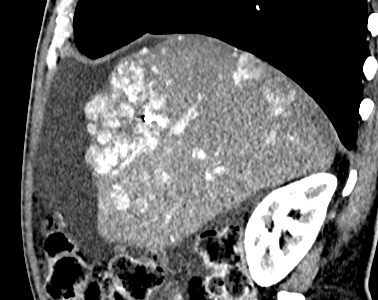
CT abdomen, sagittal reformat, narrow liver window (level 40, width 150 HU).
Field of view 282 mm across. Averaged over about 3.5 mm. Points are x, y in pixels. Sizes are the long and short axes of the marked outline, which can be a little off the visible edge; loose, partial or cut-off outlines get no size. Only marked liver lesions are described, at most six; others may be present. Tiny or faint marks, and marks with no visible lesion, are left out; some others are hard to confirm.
- Findings: There are at least five marked areas on this plane; they are parts of at least four liver lesions. (1) Large hyperattenuating mass in the liver, at (130, 118). (2a) Slightly hyperattenuating part in the right hepatic lobe, posteriorly, subcapsular, at (281, 94). (2b) Hyperattenuating part, in the right hepatic lobe, abutting the liver capsule, at (250, 68). (3) Ovoid hyperattenuating focal lesion, 11 x 7 mm, in the right hepatic lobe, at (197, 153). (4) Hyperattenuating focal lesion in the right hepatic lobe, at (164, 176). Only its margin lies in this plane.
- Appearance: Lesion 1's attenuation is about 75 HU; the adjacent liver is about 50 HU. Its attenuation is heterogeneous. Its outline is notched, as when neighboring lesions touch. It contains markedly hyperattenuating material (over 500 HU).
- Impression: Multiple liver lesions. All are hyperattenuating to the liver.